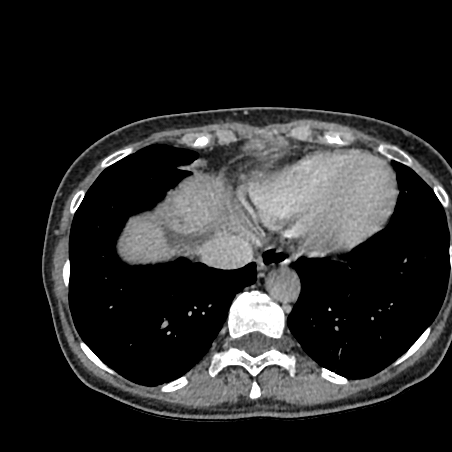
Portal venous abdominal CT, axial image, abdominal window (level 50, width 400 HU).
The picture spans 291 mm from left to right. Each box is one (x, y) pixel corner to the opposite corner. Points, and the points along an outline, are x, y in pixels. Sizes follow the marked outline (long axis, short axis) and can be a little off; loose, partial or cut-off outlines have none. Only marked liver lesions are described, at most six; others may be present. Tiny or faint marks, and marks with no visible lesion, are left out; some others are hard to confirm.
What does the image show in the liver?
There is a hypoattenuating lesion in the liver. It is larger on the slices below.
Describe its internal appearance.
It measures about 65 HU against about 85 HU in the liver around it.
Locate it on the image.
It lies at (173, 219).